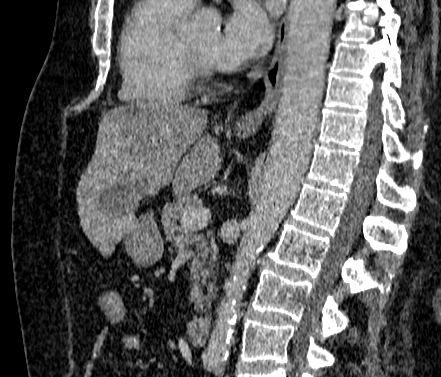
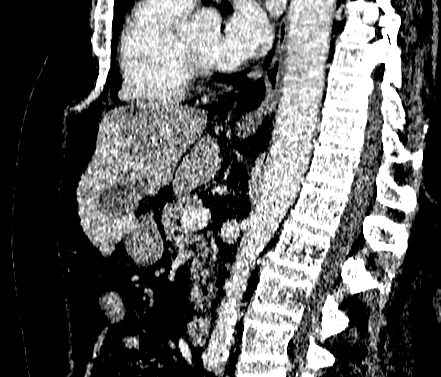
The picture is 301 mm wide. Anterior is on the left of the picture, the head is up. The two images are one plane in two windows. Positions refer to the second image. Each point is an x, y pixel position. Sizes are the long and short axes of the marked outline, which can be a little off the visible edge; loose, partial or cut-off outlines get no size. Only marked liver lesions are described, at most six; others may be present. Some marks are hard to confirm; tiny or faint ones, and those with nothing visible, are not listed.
Abdominal CT, sagittal reformat, soft-tissue window, then liver window.
Lobulated hypoattenuating mass lesion in the left lobe. It is hypoattenuating to the liver parenchyma by about 35 HU (35 versus 70 HU). It may consist of adjoining lesions. Location on the image: (117, 200).